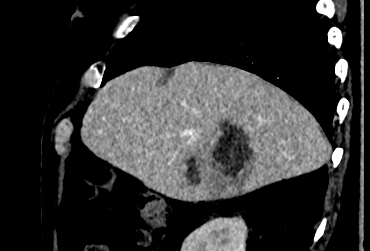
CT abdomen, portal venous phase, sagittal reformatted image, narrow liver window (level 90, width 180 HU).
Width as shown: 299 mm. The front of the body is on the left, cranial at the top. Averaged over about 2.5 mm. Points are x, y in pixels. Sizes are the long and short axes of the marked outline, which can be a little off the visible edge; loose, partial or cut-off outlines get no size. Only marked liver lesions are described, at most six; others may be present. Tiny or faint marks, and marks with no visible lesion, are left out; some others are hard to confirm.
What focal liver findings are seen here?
This plane shows a large lobulated hypoattenuating lesion in the right lobe.
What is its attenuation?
Its attenuation is about 45 HU; the adjacent liver is about 100 HU. It enhances only in part, measuring from about 20 to 90 HU. It could be a cluster of lesions or two adjacent lesions that have merged.
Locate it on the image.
Location on the image: (226, 172).